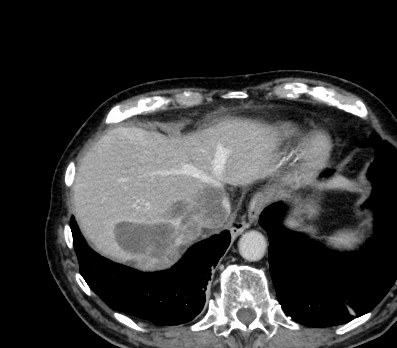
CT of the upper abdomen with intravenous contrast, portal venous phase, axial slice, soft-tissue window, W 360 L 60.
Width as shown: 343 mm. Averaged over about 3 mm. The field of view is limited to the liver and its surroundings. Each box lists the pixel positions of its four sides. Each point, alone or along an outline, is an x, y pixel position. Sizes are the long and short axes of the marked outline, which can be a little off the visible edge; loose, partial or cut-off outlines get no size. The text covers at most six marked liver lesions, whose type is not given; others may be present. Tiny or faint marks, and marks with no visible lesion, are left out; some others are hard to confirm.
Description: Hypoattenuating, poorly enhancing mass lesion mostly in the right hepatic lobe, about 96 x 37 mm overall. It measures about 50 HU against about 110 HU in the liver around it. It could be a cluster of lesions or two adjacent lesions that have merged. Outline: (205, 190) (218, 195) (222, 221) (192, 238) (179, 234) (176, 255) (171, 261) (145, 260) (118, 244) (115, 226) (120, 222) (168, 223) (178, 231) (181, 220) (168, 215) (171, 205) (177, 201) (192, 203).
IMPRESSION: Hypoattenuating, poorly enhancing mass lesion mostly in the right hepatic lobe, 9.6 cm on this slice.